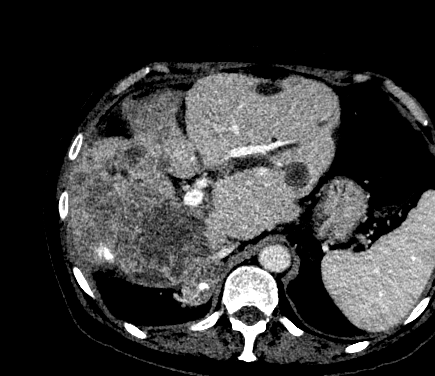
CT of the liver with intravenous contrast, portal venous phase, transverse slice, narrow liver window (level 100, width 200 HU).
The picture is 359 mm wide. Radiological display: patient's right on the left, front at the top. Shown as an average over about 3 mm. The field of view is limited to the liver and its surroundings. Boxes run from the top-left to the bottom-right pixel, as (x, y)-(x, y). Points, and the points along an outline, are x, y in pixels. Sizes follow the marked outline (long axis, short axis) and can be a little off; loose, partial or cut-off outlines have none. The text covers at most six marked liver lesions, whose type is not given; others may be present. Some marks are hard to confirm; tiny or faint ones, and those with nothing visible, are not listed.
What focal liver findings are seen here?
This slice shows at least four marked liver lesions. (1) Large hypoattenuating lesion, mainly in the right lobe, at (123, 223). (2) Hypoattenuating, poorly enhancing focal lesion, 2.4 x 2.2 cm, in the left liver lobe, outline (293, 162) (303, 163) (307, 167) (309, 174) (309, 180) (306, 185) (296, 190) (288, 185) (285, 181) (284, 167). (3) 2.0 x 1.3 cm hypoattenuating lesion in the left liver lobe, abutting the liver capsule, outline (263, 80) (269, 80) (272, 83) (275, 82) (280, 88) (279, 91) (271, 95) (263, 95) (257, 92) (256, 90) (257, 84). (4) Rounded hypoattenuating lesion, 1.2 x 1.1 cm, in the liver, outline (161, 157) (168, 158) (169, 160) (169, 166) (165, 170) (160, 170) (157, 167) (158, 160).
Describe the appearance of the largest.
Lesion 1 measures about 75 HU against about 105 HU in the liver around it. Its attenuation is heterogeneous, from about 40 to 110 HU. Its outline is notched, as when neighboring lesions touch.